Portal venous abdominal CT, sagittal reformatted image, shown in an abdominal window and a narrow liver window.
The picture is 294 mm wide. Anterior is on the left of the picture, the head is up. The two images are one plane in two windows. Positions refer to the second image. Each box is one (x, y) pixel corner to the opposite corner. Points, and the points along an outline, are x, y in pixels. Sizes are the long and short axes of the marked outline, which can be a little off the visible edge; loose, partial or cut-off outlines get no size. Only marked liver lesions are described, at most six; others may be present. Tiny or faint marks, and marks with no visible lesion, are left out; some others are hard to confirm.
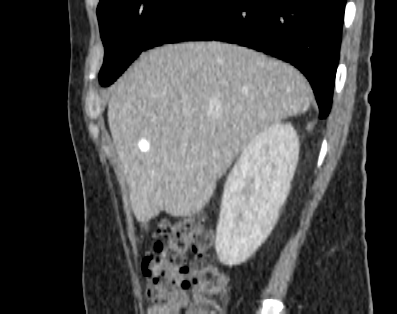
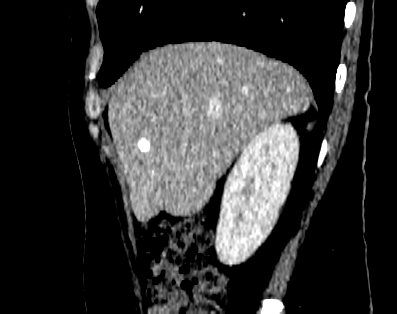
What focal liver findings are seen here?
This plane shows a round markedly hyperattenuating lesion in the right liver lobe, anteriorly, about 1.0 x 0.9 cm.
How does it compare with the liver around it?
It contains markedly hyperattenuating material (over 300 HU) at (144, 146).
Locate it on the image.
Outline: 141,138 145,138 145,140 148,141 149,148 147,150 140,150 138,148 138,143.